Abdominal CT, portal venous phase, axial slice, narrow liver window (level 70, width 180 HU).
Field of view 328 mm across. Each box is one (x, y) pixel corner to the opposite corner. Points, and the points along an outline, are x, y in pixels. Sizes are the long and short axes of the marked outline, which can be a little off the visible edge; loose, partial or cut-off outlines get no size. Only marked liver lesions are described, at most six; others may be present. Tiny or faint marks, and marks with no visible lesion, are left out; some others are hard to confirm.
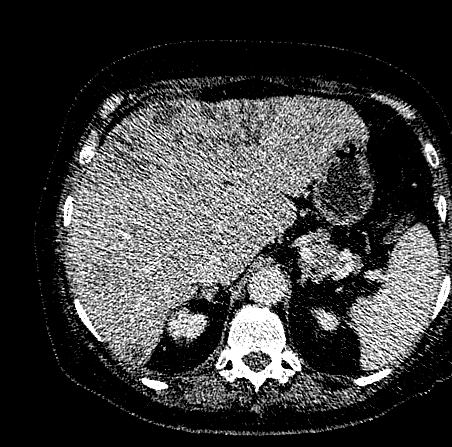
This slice shows five marked areas, which belong to three liver lesions. (1a) Large hypoattenuating part in the left hepatic lobe, subcapsular, at (237, 123). (1b) Hypoattenuating part mainly in the right lobe, at (123, 158). (2) Faintly hypoattenuating focal lesion, in the right hepatic lobe, at (102, 279). (1c) Lobulated hypoattenuating, poorly enhancing part, 3.1 x 2.3 cm overall, in the liver, within (151, 105) to (182, 143). (3) Hypoattenuating lesion in the liver, at (180, 186). This slice passes near its upper end. Part 1a measures about 65 HU against about 85 HU in the liver around it.